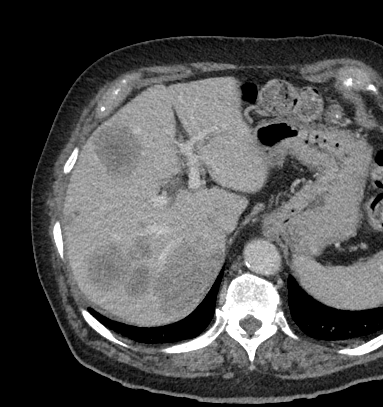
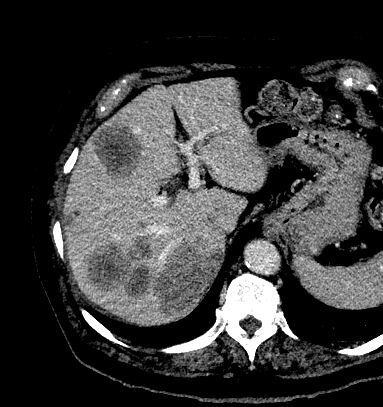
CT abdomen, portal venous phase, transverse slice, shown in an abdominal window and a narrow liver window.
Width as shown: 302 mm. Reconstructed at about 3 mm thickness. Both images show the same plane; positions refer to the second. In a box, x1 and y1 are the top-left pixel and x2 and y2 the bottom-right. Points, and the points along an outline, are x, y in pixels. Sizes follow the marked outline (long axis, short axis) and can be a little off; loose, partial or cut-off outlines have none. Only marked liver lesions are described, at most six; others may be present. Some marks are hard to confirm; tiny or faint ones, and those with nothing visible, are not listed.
Four marked liver lesions are seen on this slice. (1) Lobulated hypoattenuating lesion, 110 x 49 mm overall, mostly in the right hepatic lobe, within x1=86 y1=237 x2=223 y2=314. (2) 44 x 35 mm hypoattenuating, poorly enhancing mass lesion in the right lobe, anteriorly, within x1=92 y1=124 x2=141 y2=177. (3) Hypoattenuating lesion, 8 mm, in the right hepatic lobe, within x1=64 y1=216 x2=72 y2=224. (4) Hypoattenuating lesion, in the right liver lobe, at (76, 213). At this size, lesion 3 is too small to characterize. Lesion 1 measures about 60 HU against about 95 HU in the liver around it. Its outline is notched, as when neighboring lesions touch.